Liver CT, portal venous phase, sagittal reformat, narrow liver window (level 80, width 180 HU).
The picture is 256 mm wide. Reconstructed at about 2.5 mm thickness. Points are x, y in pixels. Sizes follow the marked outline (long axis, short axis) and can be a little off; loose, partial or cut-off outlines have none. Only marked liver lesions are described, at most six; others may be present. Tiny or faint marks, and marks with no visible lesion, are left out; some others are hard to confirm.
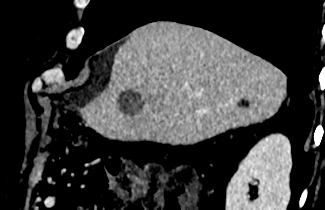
Two focal liver lesions are marked on this plane. (1) 2.3 x 2.1 cm poorly enhancing, hypoattenuating lesion mostly in the right hepatic lobe, at (130, 102). (2) Hypoattenuating lesion, 1.0 x 0.8 cm, in the right hepatic lobe, toward the back, at (243, 103). Lesion 1 is hypoattenuating to the liver parenchyma by about 50 HU (40 versus 90 HU).